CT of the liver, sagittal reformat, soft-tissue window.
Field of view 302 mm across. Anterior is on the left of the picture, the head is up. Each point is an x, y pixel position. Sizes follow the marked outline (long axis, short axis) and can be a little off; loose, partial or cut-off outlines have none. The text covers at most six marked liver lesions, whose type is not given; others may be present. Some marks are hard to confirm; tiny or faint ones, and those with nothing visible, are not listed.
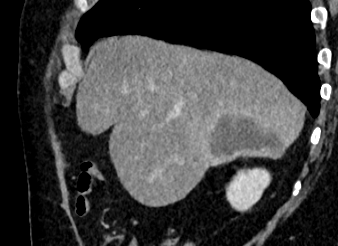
FINDINGS: This plane shows a hypoattenuating lesion in the right liver lobe, about 65 x 39 mm. Its attenuation is about 30 HU; the adjacent liver is about 80 HU.
Conclusion: Hypoattenuating lesion in the right liver lobe, 6.5 cm on this plane.